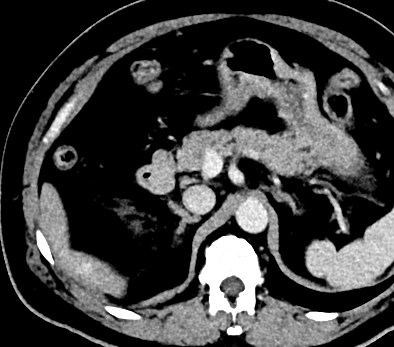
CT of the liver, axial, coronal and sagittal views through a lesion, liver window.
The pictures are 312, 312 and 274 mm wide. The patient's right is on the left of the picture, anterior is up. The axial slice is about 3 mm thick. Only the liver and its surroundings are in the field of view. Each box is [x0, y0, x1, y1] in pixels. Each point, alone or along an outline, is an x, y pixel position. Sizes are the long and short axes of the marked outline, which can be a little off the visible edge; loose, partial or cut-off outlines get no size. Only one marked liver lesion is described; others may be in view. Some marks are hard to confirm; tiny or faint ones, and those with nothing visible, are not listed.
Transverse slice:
Hyperattenuating lesion in the right hepatic lobe, posteriorly, about 16 x 12 mm. It is hyperattenuating to the liver parenchyma by about 30 HU (100 versus 70 HU). Its bounding box is [75, 263, 92, 277].
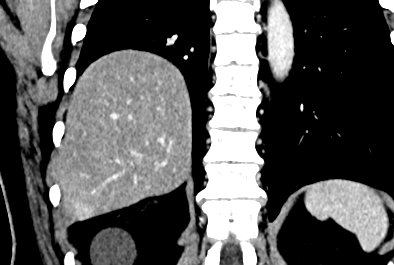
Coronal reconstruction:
It lies at (79, 210).
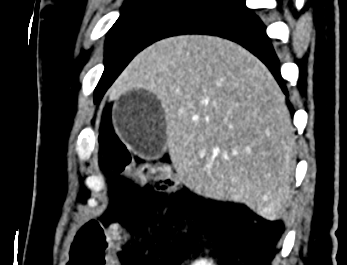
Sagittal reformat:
Position: (269, 210).
IMPRESSION: Hyperattenuating lesion in the right hepatic lobe.